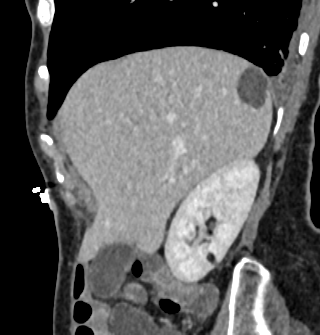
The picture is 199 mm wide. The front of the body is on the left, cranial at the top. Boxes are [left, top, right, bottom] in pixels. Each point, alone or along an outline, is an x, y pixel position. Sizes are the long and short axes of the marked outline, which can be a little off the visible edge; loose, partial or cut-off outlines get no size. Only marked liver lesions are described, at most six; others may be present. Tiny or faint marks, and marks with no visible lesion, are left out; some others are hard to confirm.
Liver CT, portal venous phase, sagittal reformatted image, abdominal window (level 60, width 360 HU).
A hypoattenuating lesion is seen in the right lobe, posteriorly, subcapsular; it measures about 26 by 19 mm on this plane. It is hypoattenuating to the liver parenchyma by about 95 HU (10 versus 105 HU). It is well circumscribed. Outline: 249,68 257,69 261,72 267,82 264,102 260,107 252,107 241,99 238,92 238,82 240,77 243,72.